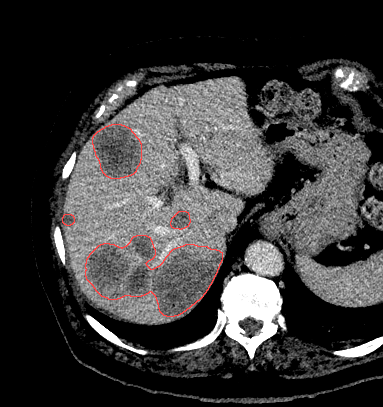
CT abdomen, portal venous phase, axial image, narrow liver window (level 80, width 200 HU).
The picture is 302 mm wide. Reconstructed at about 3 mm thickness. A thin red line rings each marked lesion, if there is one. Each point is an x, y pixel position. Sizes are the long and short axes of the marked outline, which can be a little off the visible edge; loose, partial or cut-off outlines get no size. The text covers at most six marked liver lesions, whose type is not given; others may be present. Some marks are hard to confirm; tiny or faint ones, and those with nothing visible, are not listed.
Findings: Four marked liver lesions are seen on this slice. (1) Hypoattenuating, poorly enhancing mass, 108 by 49 mm overall, mostly in the right hepatic lobe, subcapsular, at (183, 278). (2) Rounded poorly enhancing, hypoattenuating lesion, 42 by 37 mm, in the right lobe, anteriorly, at (119, 151). (3) 16 by 12 mm ovoid hypoattenuating focal lesion in the liver, at (181, 220). (4) 9 mm hypoattenuating focal lesion in the right lobe, at (68, 219). At this size, lesion 4 is too small to characterize. Lesion 1 measures about 60 HU against about 95 HU in the liver around it. Its outline is notched, as when neighboring lesions touch.
IMPRESSION: Multiple liver lesions, up to 10.8 cm here. All are hypoattenuating to the liver.